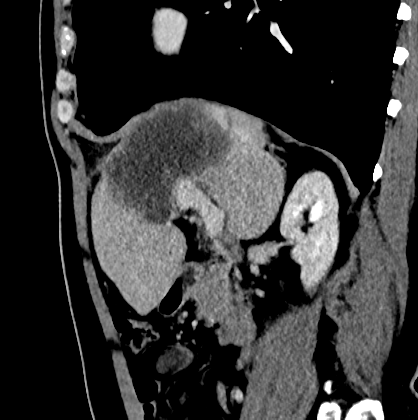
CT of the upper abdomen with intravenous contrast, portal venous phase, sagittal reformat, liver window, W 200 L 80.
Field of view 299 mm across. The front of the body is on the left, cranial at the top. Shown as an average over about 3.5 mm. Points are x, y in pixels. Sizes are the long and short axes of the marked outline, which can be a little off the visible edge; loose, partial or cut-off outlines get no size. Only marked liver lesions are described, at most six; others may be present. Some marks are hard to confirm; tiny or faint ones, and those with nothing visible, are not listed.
- Findings: A hypoattenuating, poorly enhancing mass is seen in the liver, subcapsular; it measures about 95 by 62 mm on this plane.
- Appearance: It is hypoattenuating to the liver parenchyma by about 60 HU (35 versus 95 HU).
- Impression: Hypoattenuating, poorly enhancing mass, 9.5 cm, in the liver.